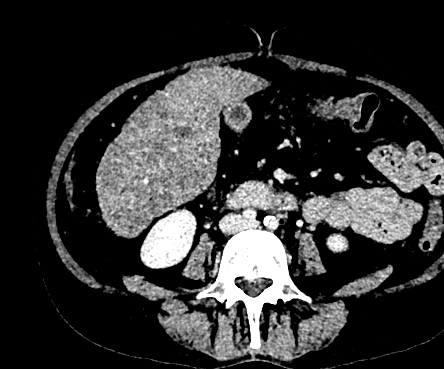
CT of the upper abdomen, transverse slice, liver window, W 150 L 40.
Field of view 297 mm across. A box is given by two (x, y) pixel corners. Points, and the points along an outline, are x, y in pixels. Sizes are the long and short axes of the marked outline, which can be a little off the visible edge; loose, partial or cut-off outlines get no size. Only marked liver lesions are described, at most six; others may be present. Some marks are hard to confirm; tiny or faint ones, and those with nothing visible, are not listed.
On this image: Hypoattenuating lesion in the liver, about 14 x 8 mm. It is hypoattenuating to the liver parenchyma by about 30 HU (25 versus 55 HU). Location on the image: (174, 126)-(194, 137).
Summary: Hypoattenuating lesion in the liver, 1.4 cm on this slice.